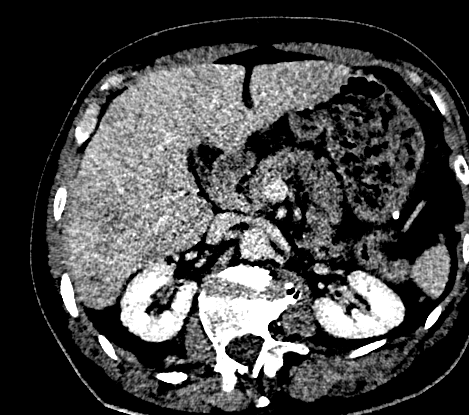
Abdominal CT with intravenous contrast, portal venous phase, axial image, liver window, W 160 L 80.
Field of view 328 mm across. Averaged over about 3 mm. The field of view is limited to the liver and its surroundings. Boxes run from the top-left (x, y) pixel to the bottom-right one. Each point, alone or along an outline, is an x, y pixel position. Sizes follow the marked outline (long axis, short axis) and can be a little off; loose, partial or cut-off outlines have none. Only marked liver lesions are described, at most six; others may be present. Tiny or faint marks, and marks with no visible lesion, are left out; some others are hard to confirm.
On this image: This slice shows at least three marked liver lesions. (1) Lobulated mildly hypoattenuating mass lesion, in the right lobe, at (111, 212). (2) Round slightly hypoattenuating mass lesion, 32 by 29 mm, in the right liver lobe, within (77, 260) to (119, 301). (3) Hypoattenuating lesion, in the liver, at (160, 184). It is larger on the slices below. Lesion 1's attenuation is about 85 HU; the adjacent liver is about 100 HU. It could be a cluster of lesions or two adjacent lesions that have merged.
Summary: Multiple liver lesions. All are hypoattenuating to the liver.